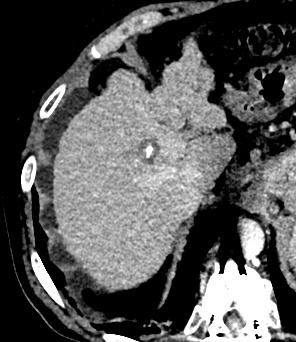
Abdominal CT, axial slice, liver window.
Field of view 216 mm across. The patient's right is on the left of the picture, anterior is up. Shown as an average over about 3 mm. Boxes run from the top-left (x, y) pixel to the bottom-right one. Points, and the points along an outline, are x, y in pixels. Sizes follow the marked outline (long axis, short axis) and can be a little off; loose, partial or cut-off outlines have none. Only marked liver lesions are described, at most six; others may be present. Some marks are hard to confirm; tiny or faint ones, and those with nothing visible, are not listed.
On this image: A mildly hypoattenuating lesion is seen in the liver; it measures about 1.6 x 1.5 cm on this slice. It is hypoattenuating to the liver parenchyma by about 10 HU (90 versus 100 HU). Its outline runs through 145,140 153,140 157,144 157,150 154,157 151,159 143,159 138,154 138,147 140,143.
IMPRESSION: Mildly hypoattenuating lesion in the liver, up to 1.6 cm here.